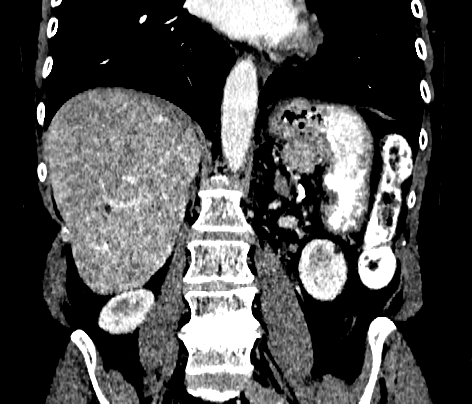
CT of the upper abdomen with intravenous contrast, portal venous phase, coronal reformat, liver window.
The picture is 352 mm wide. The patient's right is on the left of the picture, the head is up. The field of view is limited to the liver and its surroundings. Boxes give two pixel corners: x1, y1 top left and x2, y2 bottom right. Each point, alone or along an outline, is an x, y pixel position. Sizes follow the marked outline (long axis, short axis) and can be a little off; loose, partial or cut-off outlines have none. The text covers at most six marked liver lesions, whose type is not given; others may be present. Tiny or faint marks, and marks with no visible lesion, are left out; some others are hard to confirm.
- Findings: This plane shows a hypoattenuating lesion in the right hepatic lobe, about 6 mm. It is too small to characterize.
- Position: Its bounding box is x1=104 y1=205 x2=111 y2=212.
- Impression: Hypoattenuating lesion, 6 mm, in the right hepatic lobe.